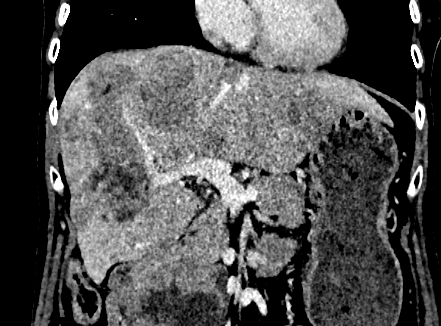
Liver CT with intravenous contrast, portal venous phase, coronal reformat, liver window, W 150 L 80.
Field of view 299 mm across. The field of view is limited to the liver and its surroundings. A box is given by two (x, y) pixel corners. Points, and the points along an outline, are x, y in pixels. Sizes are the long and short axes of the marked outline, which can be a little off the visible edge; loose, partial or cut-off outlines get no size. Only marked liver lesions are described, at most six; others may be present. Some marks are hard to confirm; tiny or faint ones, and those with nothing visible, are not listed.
This plane shows seven marked areas, which belong to four liver lesions. (1a) Hypoattenuating part, 76 x 44 mm overall, in the right hepatic lobe, within (86, 112)-(149, 222). (1b) 56 x 35 mm hypoattenuating part in the liver, within (141, 50)-(197, 130). (2) Hypoattenuating lesion, in the left lobe, at (310, 111). (1c) 33 x 21 mm hypoattenuating part in the right hepatic lobe, within (88, 66)-(133, 105). (3) Hypoattenuating lesion, in the left hepatic lobe, at (229, 69). (4) Round hypoattenuating focal lesion, 15 x 12 mm, in the left hepatic lobe, within (205, 133)-(224, 152). Part 1a is hypoattenuating to the liver parenchyma by about 30 HU (65 versus 95 HU). It enhances only in part, measuring from about 30 to 90 HU. It could be a cluster of lesions or two adjacent lesions that have merged.